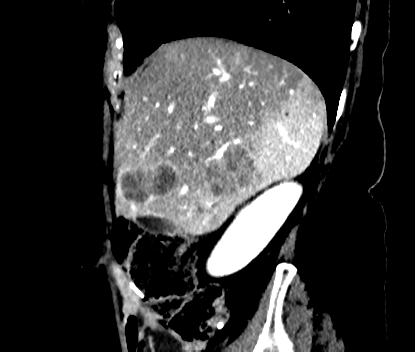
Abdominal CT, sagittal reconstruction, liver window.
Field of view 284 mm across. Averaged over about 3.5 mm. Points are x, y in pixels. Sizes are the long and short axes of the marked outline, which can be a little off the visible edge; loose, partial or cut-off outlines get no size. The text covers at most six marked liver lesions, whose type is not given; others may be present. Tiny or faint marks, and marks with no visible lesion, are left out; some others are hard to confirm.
{"findings": "This plane shows three marked areas, which belong to two liver lesions. (1a) 3.9 x 3.4 cm rounded faintly hypoattenuating part in the right hepatic lobe, at (227, 175). (2) 3.8 x 2.3 cm hypoattenuating lesion in the right hepatic lobe, toward the front, at (138, 186). (1b) Hypoattenuating part, 0.5 cm, in the right liver lobe, at (200, 210).", "appearance": "Part 1a is hypoattenuating to the liver parenchyma by about 15 HU (85 versus 100 HU).", "impression": "Multiple liver lesions in the right lobe, up to 3.9 cm here. All are hypoattenuating to the liver."}